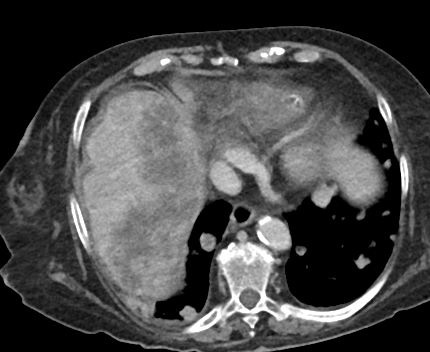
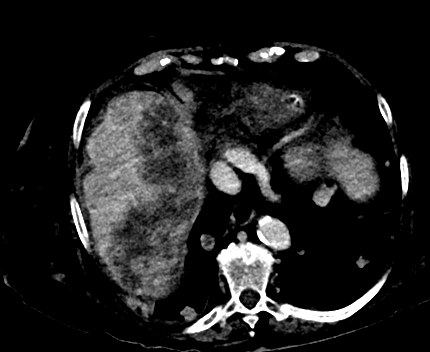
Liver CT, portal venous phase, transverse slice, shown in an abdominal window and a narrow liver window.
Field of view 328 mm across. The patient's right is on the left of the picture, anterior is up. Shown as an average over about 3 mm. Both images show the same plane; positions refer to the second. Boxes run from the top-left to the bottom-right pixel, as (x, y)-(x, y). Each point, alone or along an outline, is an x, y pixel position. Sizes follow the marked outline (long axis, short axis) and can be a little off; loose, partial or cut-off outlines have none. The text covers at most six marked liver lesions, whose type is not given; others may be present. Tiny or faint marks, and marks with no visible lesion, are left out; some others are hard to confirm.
- Findings: There is a large lobulated hypoattenuating mass lesion mostly in the right hepatic lobe.
- Appearance: Its attenuation is about 60 HU; the adjacent liver is about 105 HU. It enhances only in part, measuring from about 30 to 90 HU. It could be a cluster of lesions or two adjacent lesions that have merged.
- Position: (151, 234).
- Impression: Large lobulated hypoattenuating mass lesion mostly in the right hepatic lobe on this slice.